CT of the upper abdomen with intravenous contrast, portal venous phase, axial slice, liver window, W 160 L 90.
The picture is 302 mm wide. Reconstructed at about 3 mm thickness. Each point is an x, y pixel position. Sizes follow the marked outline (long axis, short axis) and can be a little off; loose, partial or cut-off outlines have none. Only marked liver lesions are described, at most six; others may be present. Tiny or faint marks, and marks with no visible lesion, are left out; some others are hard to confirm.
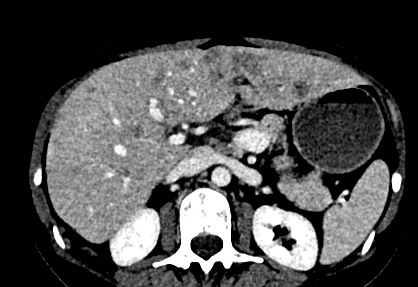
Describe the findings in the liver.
This slice shows five marked liver lesions. (1) Slightly hypoattenuating lesion in the left hepatic lobe, at (218, 61). (2) Round hypoattenuating lesion, 12 by 12 mm, in the left hepatic lobe, at (301, 89). (3) 8 mm hypoattenuating lesion in the liver, at (136, 130). (4) 7 mm hypoattenuating focal lesion in the liver, at (158, 79). (5) Hypoattenuating lesion, 6 mm, in the left hepatic lobe, at (184, 64). At this size, lesion 5 is too small to characterize.
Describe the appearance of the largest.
Lesion 1 is hypoattenuating to the liver parenchyma by about 15 HU (80 versus 95 HU). It could be a cluster of lesions or two adjacent lesions that have merged.